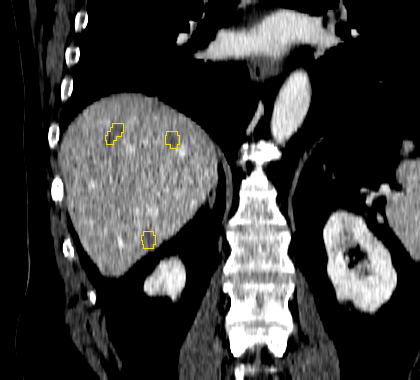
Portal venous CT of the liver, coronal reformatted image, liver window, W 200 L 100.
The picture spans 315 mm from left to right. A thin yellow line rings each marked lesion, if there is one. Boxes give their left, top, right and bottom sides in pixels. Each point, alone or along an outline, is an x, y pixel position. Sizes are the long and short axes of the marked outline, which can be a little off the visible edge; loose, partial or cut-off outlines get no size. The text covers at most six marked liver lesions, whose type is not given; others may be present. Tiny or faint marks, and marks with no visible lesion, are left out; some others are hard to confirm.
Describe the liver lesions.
Three focal liver lesions are marked on this plane. (1) 18 by 8 mm hypoattenuating lesion in the right lobe, at (117, 128). (2) Ovoid hypoattenuating lesion, 13 by 10 mm, in the right hepatic lobe, at (148, 239). (3) 13 by 10 mm hypoattenuating focal lesion in the right lobe, at (171, 138).
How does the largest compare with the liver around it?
Lesion 1's attenuation is about 70 HU; the adjacent liver is about 110 HU.